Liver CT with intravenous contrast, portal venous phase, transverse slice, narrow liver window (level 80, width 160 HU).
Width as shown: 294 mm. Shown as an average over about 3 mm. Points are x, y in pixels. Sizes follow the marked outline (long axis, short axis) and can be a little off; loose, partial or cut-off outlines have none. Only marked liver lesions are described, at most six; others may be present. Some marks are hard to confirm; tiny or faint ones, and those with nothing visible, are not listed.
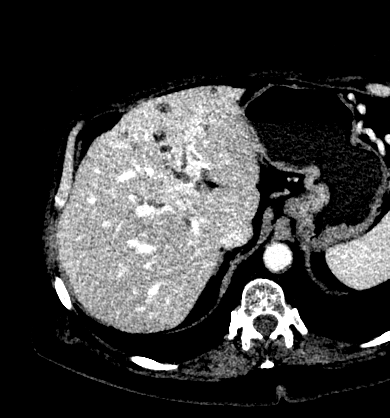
Three marked liver lesions are seen on this slice. (1) Round hypoattenuating, poorly enhancing lesion, 1.0 x 0.8 cm, in the liver, at (163, 107). (2) 0.9 cm hypoattenuating lesion in the liver, at (159, 136). (3) Hypoattenuating focal lesion in the liver, at (164, 149). Lesion 1 measures about 60 HU against about 120 HU in the liver around it. Its margin is well defined.